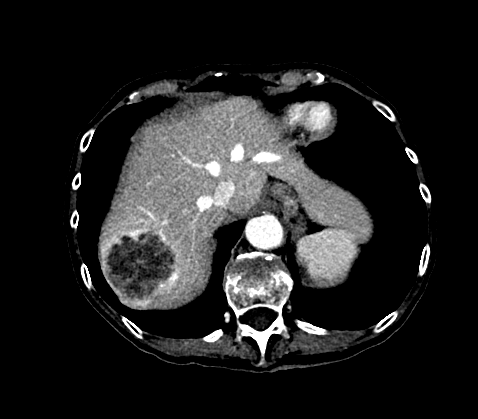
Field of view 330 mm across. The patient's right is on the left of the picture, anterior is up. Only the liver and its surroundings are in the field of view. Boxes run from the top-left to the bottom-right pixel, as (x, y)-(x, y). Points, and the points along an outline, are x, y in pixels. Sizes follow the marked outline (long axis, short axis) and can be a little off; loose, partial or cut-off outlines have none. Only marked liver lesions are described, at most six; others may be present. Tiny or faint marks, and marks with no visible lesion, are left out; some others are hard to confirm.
CT abdomen, axial slice, liver window.
There is a hypoattenuating lesion in the right hepatic lobe, toward the back, abutting the liver capsule, measuring about 4.8 x 4.4 cm. It is hypoattenuating to the liver parenchyma by about 75 HU (65 versus 140 HU). It is heterogeneous, ranging from about 40 to 95 HU. Its outline runs through (142, 234) (151, 234) (157, 236) (168, 248) (173, 257) (171, 272) (165, 280) (161, 281) (157, 285) (150, 296) (141, 298) (124, 297) (113, 287) (106, 275) (105, 258) (110, 247) (123, 237) (126, 236) (136, 238).